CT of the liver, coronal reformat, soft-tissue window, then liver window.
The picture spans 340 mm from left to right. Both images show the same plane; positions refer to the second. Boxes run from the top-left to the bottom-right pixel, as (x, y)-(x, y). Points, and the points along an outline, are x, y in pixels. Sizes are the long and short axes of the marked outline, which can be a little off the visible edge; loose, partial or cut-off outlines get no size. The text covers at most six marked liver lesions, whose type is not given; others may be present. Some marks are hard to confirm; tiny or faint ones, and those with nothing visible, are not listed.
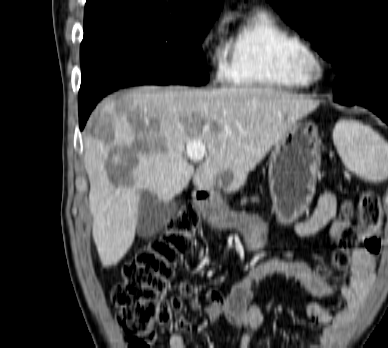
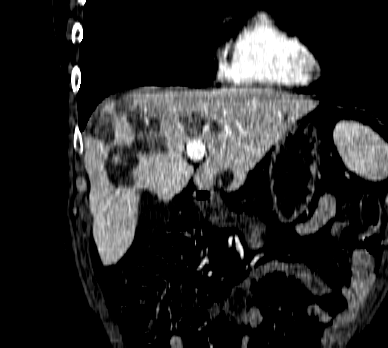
FINDINGS: This plane shows three marked areas, which belong to two liver lesions. (1a) Hypoattenuating part mainly in the right lobe, 72 by 66 mm overall, outline (124, 108) (126, 111) (138, 111) (142, 117) (155, 117) (166, 145) (164, 153) (137, 154) (138, 161) (133, 168) (129, 187) (110, 184) (104, 162) (112, 143) (96, 139) (87, 130) (89, 123) (97, 114) (98, 117) (105, 117) (112, 123) (114, 145) (130, 145) (134, 134). (1b) Lobulated hypoattenuating part, 36 by 21 mm overall, in the liver, within (181, 111)-(220, 136). (2) Hypoattenuating lesion, 21 by 17 mm, in the left lobe, within (213, 168)-(233, 187). Part 1a's attenuation is about 60 HU; the adjacent liver is about 120 HU. It may consist of adjoining lesions. Its margin is well defined.
Impression: Multiple liver lesions in both lobes, up to 7.2 cm here. All are hypoattenuating to the liver.